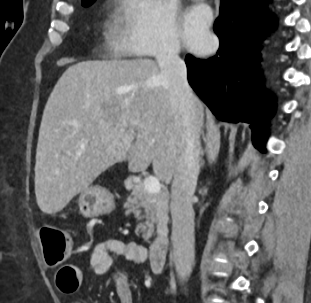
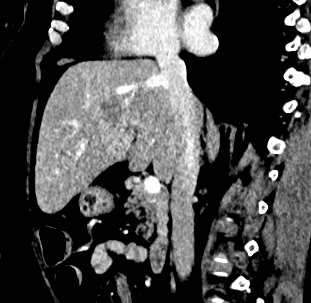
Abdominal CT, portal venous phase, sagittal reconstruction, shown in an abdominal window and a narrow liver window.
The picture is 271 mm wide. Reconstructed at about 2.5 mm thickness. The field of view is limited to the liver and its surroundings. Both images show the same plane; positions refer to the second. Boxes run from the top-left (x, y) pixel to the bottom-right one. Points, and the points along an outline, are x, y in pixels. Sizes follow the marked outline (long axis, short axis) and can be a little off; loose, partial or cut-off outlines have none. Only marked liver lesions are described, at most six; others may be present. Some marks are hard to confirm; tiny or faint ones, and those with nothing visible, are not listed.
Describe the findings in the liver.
Round hypoattenuating lesion in the left hepatic lobe, about 23 x 21 mm.
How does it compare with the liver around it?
It is hypoattenuating to the liver parenchyma by about 25 HU (70 versus 95 HU).
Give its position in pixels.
Outline: 110,99 118,100 122,104 123,108 123,113 119,120 114,123 105,121 103,113 100,108 100,102.